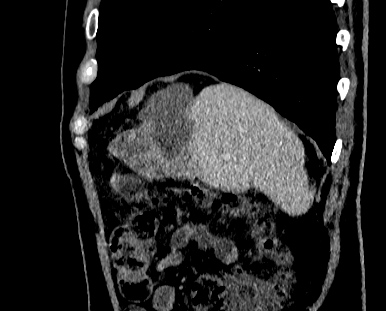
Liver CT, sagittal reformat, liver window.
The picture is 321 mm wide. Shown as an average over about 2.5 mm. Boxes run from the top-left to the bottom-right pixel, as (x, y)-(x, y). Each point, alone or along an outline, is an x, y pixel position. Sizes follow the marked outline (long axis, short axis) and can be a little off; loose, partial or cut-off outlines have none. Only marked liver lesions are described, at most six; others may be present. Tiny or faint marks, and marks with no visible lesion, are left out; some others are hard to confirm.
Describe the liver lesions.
Large hypoattenuating mass lesion in the right liver lobe, subcapsular.
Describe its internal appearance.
It is hypoattenuating to the liver parenchyma by about 45 HU (35 versus 80 HU).
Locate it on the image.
It lies at (160, 147).